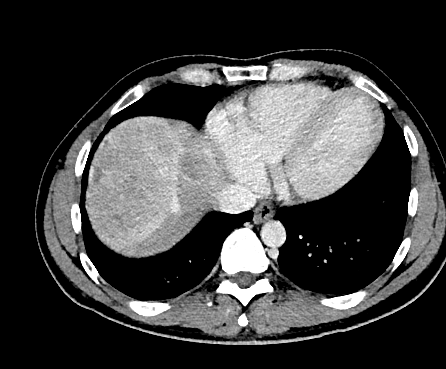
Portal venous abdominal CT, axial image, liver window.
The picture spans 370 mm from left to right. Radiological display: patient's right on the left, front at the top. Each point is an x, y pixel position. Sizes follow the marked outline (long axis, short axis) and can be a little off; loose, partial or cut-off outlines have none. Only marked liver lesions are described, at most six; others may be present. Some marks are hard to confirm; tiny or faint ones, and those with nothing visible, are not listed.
{"findings": "A large lobulated lesion is seen mainly in the right lobe.", "appearance": "Its outline is notched, as when neighboring lesions touch.", "position": "It lies at (133, 183).", "impression": "Large lobulated lesion mainly in the right lobe on this slice."}